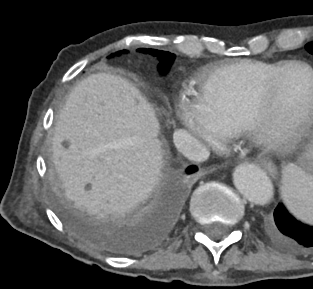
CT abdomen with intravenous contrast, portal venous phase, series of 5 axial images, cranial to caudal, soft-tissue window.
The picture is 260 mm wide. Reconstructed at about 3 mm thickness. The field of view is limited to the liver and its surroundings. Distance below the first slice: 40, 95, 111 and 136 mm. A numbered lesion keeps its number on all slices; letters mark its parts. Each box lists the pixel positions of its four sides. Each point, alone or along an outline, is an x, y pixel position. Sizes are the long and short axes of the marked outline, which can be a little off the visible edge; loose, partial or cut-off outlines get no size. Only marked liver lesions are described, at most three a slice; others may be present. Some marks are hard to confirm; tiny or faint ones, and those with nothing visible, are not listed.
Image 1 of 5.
At least two marked liver lesions are seen on this slice. (1) Hypoattenuating focal lesion, 0.8 cm, in the right liver lobe, within left=61, top=140, right=70, bottom=148. (2) Hypoattenuating focal lesion, 0.7 cm, in the right hepatic lobe, within left=85, top=183, right=91, bottom=190. At this size, both are too small to characterize.
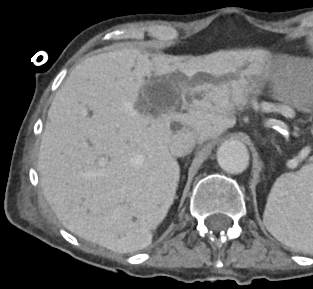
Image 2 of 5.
This slice shows at least three marked liver lesions. (3) Large hypoattenuating lesion, in the liver, at (175, 89). (4) 1.1 x 1.0 cm rounded hypoattenuating lesion in the liver, within left=170, top=121, right=182, bottom=132. (5) 0.5 cm hypoattenuating focal lesion in the right lobe, posteriorly, within left=131, top=217, right=136, bottom=221. At this size, lesion 5 is too small to characterize.
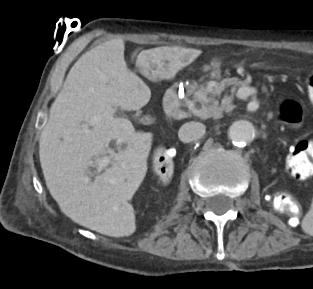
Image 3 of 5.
(6) A hypoattenuating focal lesion is seen in the right hepatic lobe; it measures about 0.5 cm on this slice. It is too small to characterize. Position: left=59, top=137, right=63, bottom=141.
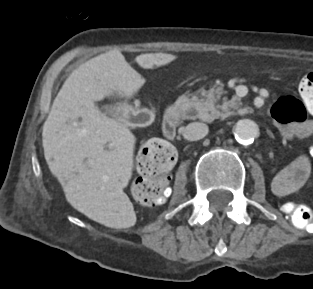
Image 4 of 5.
(7) Hypoattenuating lesion in the right lobe, about 0.4 cm. At this size it is too small to characterize. Its bounding box is left=50, top=157, right=54, bottom=161.
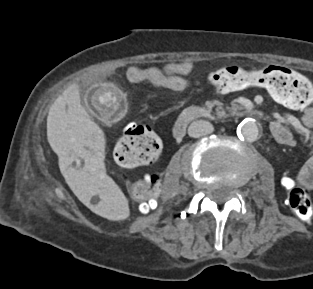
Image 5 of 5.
(8) Hypoattenuating lesion in the right liver lobe, toward the back, about 1.0 x 0.8 cm. It is hypoattenuating to the liver parenchyma by about 100 HU (0 versus 100 HU). It is well defined. Its bounding box is left=90, top=195, right=99, bottom=205.
IMPRESSION: More than 15 liver lesions are marked in the scan.